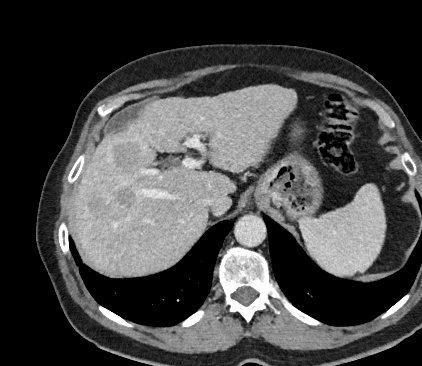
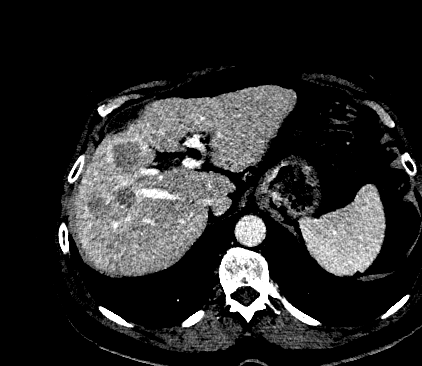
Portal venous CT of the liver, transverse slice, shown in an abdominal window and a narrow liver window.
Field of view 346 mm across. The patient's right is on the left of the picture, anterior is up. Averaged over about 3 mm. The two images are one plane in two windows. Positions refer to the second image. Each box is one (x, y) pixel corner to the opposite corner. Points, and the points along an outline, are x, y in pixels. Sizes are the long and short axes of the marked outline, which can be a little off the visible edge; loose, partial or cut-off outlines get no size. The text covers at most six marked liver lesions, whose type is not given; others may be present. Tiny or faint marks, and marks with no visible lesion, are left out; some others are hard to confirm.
On this image: Three focal liver lesions are marked on this slice. (1) 26 by 24 mm hypoattenuating lesion in the liver, within (113, 142) to (140, 172). (2) Round hypoattenuating lesion, 16 by 15 mm, in the liver, within (115, 188) to (134, 206). (3) Hypoattenuating lesion, in the liver, at (95, 203). It is larger on the slices above. Lesion 1's attenuation is about 90 HU; the adjacent liver is about 120 HU.
Conclusion: Three liver lesions, the largest 2.6 cm on this slice. All are hypoattenuating to the liver.